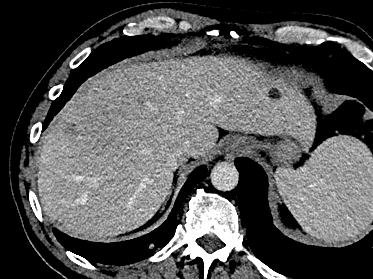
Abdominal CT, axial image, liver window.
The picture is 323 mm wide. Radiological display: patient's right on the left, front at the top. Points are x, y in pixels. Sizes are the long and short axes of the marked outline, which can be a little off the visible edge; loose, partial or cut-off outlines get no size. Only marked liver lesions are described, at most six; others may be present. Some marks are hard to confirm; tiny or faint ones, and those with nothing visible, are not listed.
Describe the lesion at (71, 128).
Round hypoattenuating focal lesion in the right liver lobe, about 10 x 9 mm. It measures about 60 HU against about 85 HU in the liver around it.
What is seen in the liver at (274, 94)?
Rounded hypoattenuating lesion in the left lobe, about 12 x 10 mm. Its attenuation is about 5 HU; the adjacent liver is about 80 HU. It is well defined.